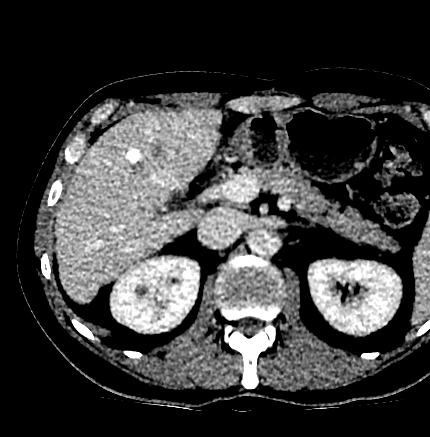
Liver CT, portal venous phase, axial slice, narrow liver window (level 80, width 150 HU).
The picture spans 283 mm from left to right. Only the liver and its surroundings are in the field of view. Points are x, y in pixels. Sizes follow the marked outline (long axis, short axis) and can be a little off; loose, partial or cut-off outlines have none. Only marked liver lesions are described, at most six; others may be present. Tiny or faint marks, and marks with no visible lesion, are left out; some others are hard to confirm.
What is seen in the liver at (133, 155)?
Markedly hyperattenuating lesion in the right hepatic lobe. This slice passes near its upper end. It contains markedly hyperattenuating material (over 300 HU).
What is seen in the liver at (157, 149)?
Hypoattenuating lesion in the liver. It is larger on the slices below.